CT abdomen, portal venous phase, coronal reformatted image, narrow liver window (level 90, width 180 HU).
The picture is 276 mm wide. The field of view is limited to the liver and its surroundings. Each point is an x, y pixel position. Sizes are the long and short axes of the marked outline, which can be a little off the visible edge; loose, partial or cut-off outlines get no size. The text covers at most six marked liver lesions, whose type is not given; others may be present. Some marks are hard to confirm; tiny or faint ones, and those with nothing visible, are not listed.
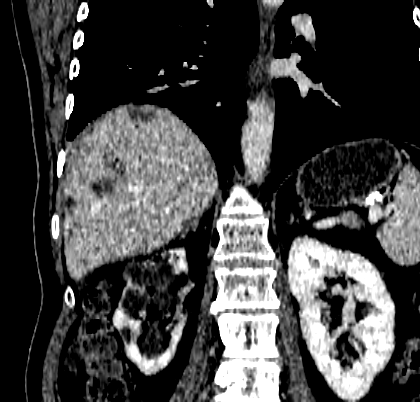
Findings: This plane shows three marked liver lesions. (1) Hypoattenuating, poorly enhancing lesion, in the right lobe, at (107, 185). (2) Ovoid poorly enhancing, hypoattenuating focal lesion, 1.7 x 1.0 cm, in the right liver lobe, subcapsular, at (142, 114). (3) 0.7 cm hypoattenuating focal lesion in the right liver lobe, at (69, 204). At this size, lesion 3 is too small to characterize. Lesion 1's attenuation is about 60 HU; the adjacent liver is about 105 HU.
IMPRESSION: Three liver lesions in the right lobe on this plane. All are hypoattenuating to the liver.